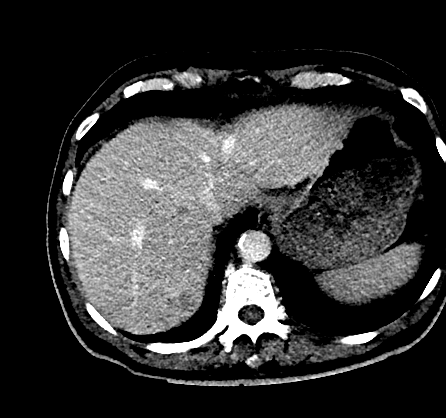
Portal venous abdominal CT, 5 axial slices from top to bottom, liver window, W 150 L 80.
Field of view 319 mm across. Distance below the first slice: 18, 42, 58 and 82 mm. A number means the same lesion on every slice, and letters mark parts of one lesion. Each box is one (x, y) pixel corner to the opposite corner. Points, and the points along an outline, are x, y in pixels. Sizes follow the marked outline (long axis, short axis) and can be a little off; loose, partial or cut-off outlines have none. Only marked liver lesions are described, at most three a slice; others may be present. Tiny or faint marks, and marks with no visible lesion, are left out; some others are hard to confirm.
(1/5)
This slice shows two marked liver lesions. (1) 1.2 x 1.0 cm slightly hypoattenuating lesion in the right liver lobe, posteriorly, within (179, 292) to (194, 305). (2) 0.6 x 0.4 cm hypoattenuating lesion in the right hepatic lobe, within (179, 208) to (186, 213). Lesion 2 is too small to characterize. Lesion 1 measures about 75 HU against about 90 HU in the liver around it.
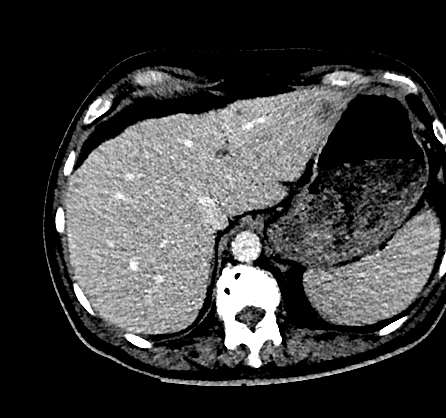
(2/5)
(3) Hypoattenuating lesion in the left hepatic lobe, about 1.5 x 1.2 cm. It is hypoattenuating to the liver parenchyma by about 30 HU (60 versus 90 HU). Position: (315, 101) to (333, 121).
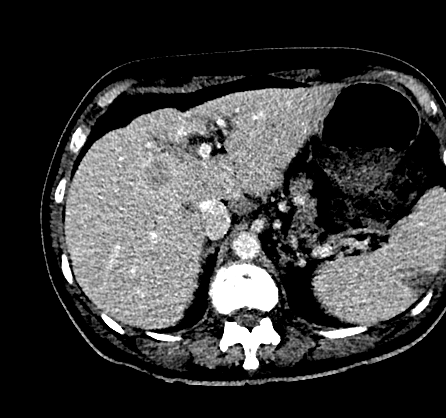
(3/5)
Two focal liver lesions are marked on this slice. (4) 2.0 x 1.8 cm round faintly hypoattenuating lesion in the liver, within (145, 161) to (168, 187). (5) Hypoattenuating lesion, in the liver, at (188, 208). Lesion 4 measures about 90 HU against about 105 HU in the liver around it.
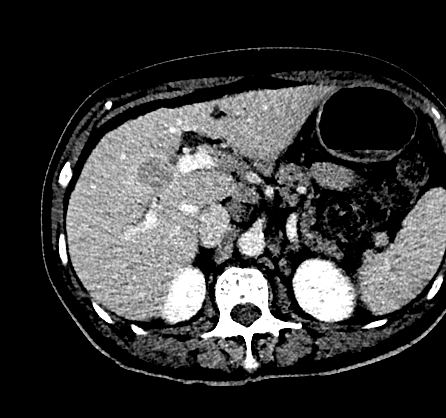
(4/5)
(4) A hypoattenuating focal lesion is seen in the liver; it measures about 2.6 x 2.0 cm on this slice. It is hypoattenuating to the liver parenchyma by about 20 HU (85 versus 105 HU). Position: (138, 159) to (172, 189).
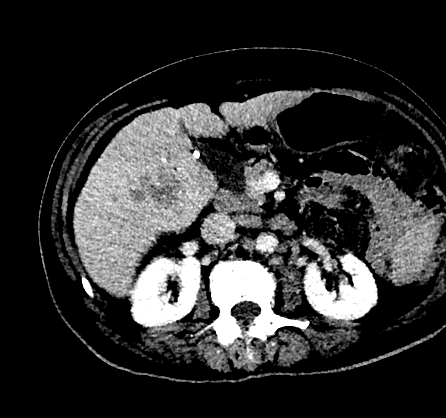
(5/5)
(6) There is a hypoattenuating mass mostly in the right hepatic lobe, measuring about 3.6 x 2.4 cm. Its attenuation is about 80 HU; the adjacent liver is about 110 HU. Its bounding box is (131, 174) to (180, 208).
Conclusion: These slices show six marked liver lesions in both lobes. The largest spans 37 mm transverse, 26 mm anteroposterior and 28 mm craniocaudal, volume about 11 mL.